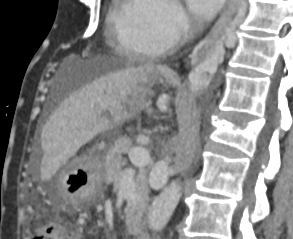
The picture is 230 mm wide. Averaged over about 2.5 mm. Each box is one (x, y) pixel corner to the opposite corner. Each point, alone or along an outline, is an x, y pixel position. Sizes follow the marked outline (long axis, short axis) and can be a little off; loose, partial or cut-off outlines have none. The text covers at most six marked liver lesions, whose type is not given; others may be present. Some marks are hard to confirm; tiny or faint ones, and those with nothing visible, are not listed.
Portal venous liver CT, sagittal reformatted image, soft-tissue window.
Findings: There is a hypoattenuating lesion mainly in the left lobe. Its attenuation is about 55 HU; the adjacent liver is about 85 HU. It could be a cluster of lesions or two adjacent lesions that have merged. Location on the image: (137, 97).
Summary: Hypoattenuating lesion mainly in the left lobe on this plane.